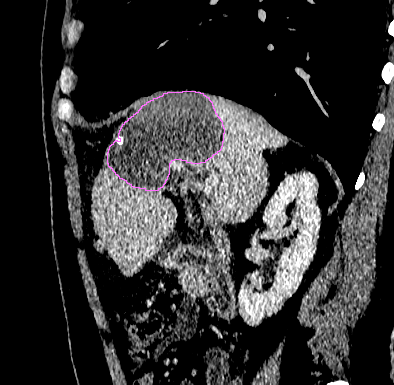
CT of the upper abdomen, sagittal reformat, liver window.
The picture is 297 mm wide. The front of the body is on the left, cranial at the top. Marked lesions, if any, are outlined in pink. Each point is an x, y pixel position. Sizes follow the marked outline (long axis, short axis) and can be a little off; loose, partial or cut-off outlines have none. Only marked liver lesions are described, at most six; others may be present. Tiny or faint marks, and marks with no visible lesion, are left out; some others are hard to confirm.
FINDINGS: Hypoattenuating mass in the liver, abutting the liver capsule, about 91 x 58 mm. It is hypoattenuating to the liver parenchyma by about 40 HU (40 versus 80 HU). A markedly hyperattenuating focus of over 500 HU lies within it.
Summary: Hypoattenuating mass, 9.1 cm, in the liver.